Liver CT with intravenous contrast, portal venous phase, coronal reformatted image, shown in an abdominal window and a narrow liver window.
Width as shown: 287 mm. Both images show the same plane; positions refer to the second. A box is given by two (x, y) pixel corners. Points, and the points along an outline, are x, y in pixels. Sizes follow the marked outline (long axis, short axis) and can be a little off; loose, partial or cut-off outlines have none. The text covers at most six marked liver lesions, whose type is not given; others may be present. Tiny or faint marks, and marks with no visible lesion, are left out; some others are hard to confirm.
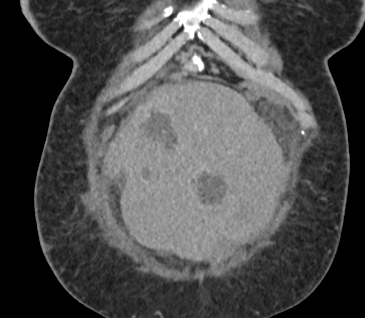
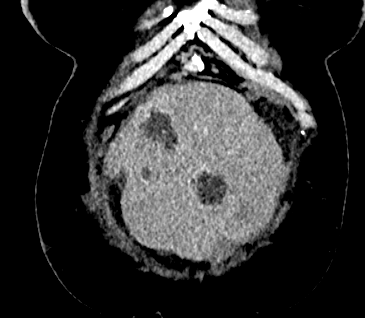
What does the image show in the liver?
Four marked liver lesions are seen on this plane. (1) Poorly enhancing, hypoattenuating lesion, 33 by 24 mm, in the liver, within (142, 112)-(176, 148). (2) 28 by 26 mm round hypoattenuating, poorly enhancing lesion in the liver, within (195, 173)-(226, 204). (3) Slightly hypoattenuating focal lesion in the liver, at (242, 212). (4) Hypoattenuating lesion, in the liver, at (146, 173). Only its margin lies in this plane.
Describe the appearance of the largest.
Lesion 1's attenuation is about 40 HU; the adjacent liver is about 85 HU.